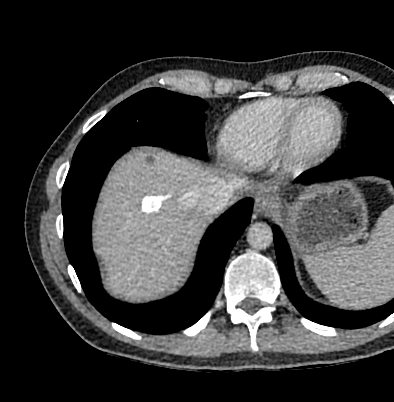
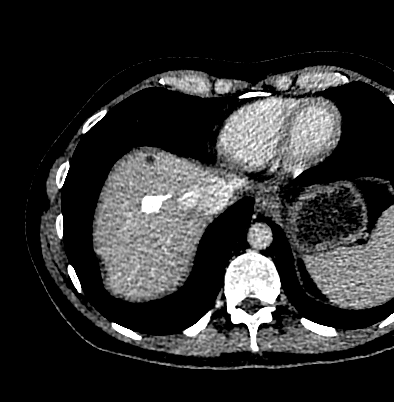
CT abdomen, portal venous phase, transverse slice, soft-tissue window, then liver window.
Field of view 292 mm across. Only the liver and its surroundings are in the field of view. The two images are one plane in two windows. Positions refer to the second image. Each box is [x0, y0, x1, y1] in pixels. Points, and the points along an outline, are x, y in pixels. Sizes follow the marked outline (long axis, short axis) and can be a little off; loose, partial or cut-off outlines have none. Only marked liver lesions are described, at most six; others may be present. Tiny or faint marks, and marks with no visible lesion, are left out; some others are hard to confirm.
FINDINGS: Two focal liver lesions are marked on this slice. (1) Rounded markedly hyperattenuating lesion, 1.6 x 1.3 cm, in the right liver lobe, outline 148,195 156,196 159,198 160,205 157,210 152,212 145,212 142,210 140,202 143,197. (2) Hypoattenuating lesion, 0.7 cm, in the right lobe, outline 148,156 153,157 153,162 147,162 146,157. Lesion 2 is too small to characterize. A markedly hyperattenuating focus of over 500 HU lies within lesion 1 at (146, 205).
Summary: Two liver lesions in the right lobe, the largest 1.6 cm on this slice.